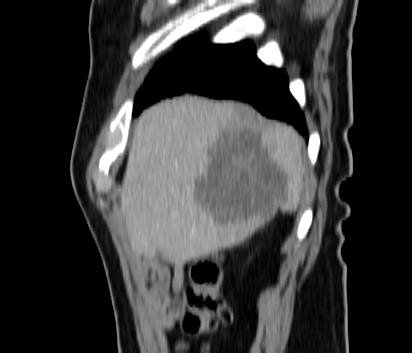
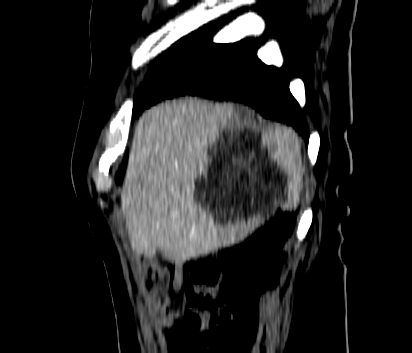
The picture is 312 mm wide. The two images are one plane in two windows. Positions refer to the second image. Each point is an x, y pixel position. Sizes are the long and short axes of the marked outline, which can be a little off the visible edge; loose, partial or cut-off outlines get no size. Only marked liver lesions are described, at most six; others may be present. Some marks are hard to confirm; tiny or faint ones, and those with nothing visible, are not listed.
Liver CT with intravenous contrast, portal venous phase, sagittal reconstruction, shown in an abdominal window and a narrow liver window.
There is a hypoattenuating lesion in the right liver lobe, measuring about 79 by 71 mm. Its attenuation is about 30 HU; the adjacent liver is about 85 HU.